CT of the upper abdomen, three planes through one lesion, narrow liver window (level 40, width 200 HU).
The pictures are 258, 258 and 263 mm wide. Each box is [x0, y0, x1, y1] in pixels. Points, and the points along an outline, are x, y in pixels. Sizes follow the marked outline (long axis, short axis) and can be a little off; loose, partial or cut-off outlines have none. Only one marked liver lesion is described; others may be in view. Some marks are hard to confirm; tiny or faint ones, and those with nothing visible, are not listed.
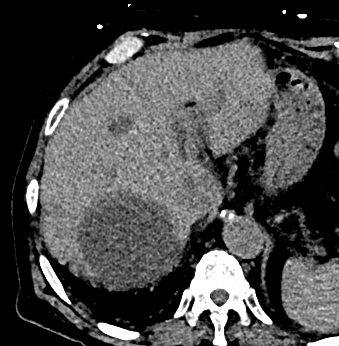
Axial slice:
Round focal lesion in the right liver lobe, abutting the liver capsule, about 79 by 72 mm. Position: [77, 194, 177, 288].
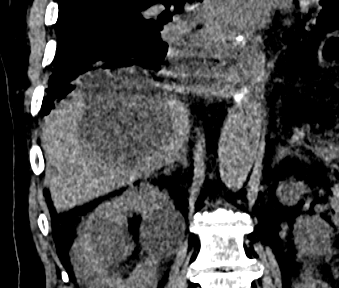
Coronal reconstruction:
83 by 74 mm. Location on the image: [77, 68, 172, 170].
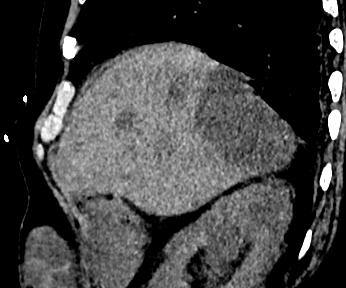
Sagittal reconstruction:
91 by 62 mm. Its bounding box is [194, 64, 292, 174].
IMPRESSION: The lesion is 7.7 x 7.7 x 8.6 cm in extent (transverse x anteroposterior x craniocaudal), about 210 mL.